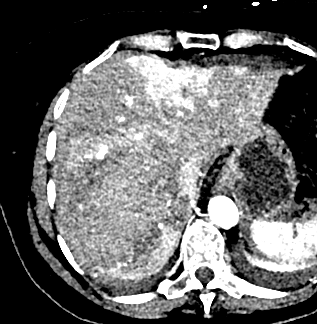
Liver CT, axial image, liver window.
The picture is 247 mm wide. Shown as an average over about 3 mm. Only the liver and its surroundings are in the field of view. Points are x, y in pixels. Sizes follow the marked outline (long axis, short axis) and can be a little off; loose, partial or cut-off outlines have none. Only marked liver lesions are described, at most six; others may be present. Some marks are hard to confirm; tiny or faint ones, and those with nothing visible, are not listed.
There is a large heterogeneous mass mostly in the right hepatic lobe. Position: (122, 211).